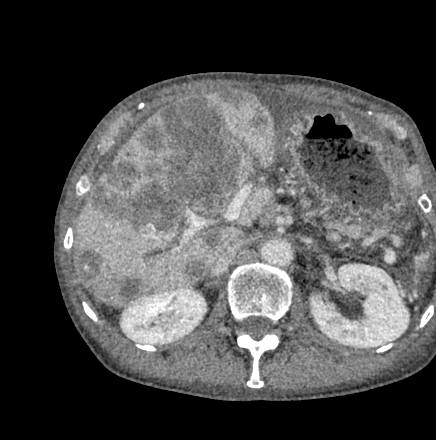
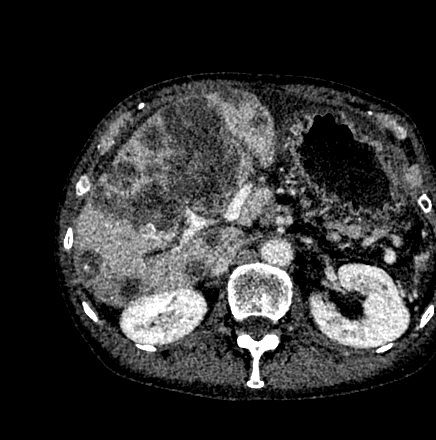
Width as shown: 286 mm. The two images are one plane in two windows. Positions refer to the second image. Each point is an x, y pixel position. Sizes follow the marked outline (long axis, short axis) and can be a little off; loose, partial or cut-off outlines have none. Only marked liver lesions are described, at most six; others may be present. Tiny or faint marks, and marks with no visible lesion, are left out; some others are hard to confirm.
Liver CT, portal venous phase, axial image, shown in an abdominal window and a narrow liver window.
This slice shows seven marked areas, which belong to two liver lesions. (1a) 10.5 x 7.9 cm hypoattenuating part in the liver, at (193, 166). (2) 2.1 x 1.6 cm oval hypoattenuating, poorly enhancing lesion in the right hepatic lobe, at (88, 261). (1b) 1.8 x 1.7 cm hypoattenuating, poorly enhancing part in the right liver lobe, toward the back, at (130, 289). (1c) 1.7 x 1.5 cm hypoattenuating part in the liver, at (195, 270). (1d) Hypoattenuating part, in the left hepatic lobe, at (235, 98). (1e) Hypoattenuating part, 1.6 x 1.3 cm, in the liver, at (211, 235). Part 1a's attenuation is about 60 HU; the adjacent liver is about 115 HU. It is partially enhancing, ranging from about 35 to 100 HU.